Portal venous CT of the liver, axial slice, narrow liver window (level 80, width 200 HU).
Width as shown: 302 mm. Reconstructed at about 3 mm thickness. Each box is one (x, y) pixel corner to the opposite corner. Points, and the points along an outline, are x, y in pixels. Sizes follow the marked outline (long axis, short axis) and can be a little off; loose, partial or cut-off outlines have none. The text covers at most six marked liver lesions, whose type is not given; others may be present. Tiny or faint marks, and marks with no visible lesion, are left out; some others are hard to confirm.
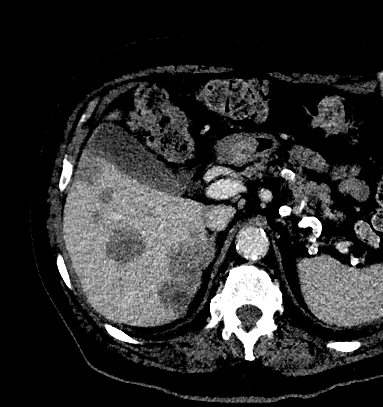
{"findings": "This slice shows five marked areas, which belong to four liver lesions. (1a) 66 by 33 mm poorly enhancing, hypoattenuating part mostly in the right hepatic lobe, subcapsular, within (158, 232) to (212, 313). (1b) 34 by 32 mm hypoattenuating, poorly enhancing part in the right hepatic lobe, within (105, 222) to (144, 263). (2) Hypoattenuating lesion, in the right hepatic lobe, at (89, 171). (3) 10 by 9 mm round hypoattenuating lesion in the right liver lobe, within (100, 190) to (111, 201). (4) 6 mm hypoattenuating lesion in the right lobe, within (93, 213) to (99, 220). At this size, lesion 4 is too small to characterize.", "appearance": "Part 1a measures about 60 HU against about 100 HU in the liver around it.", "impression": "Multiple liver lesions in the right lobe, up to 6.6 cm here. All are hypoattenuating to the liver."}